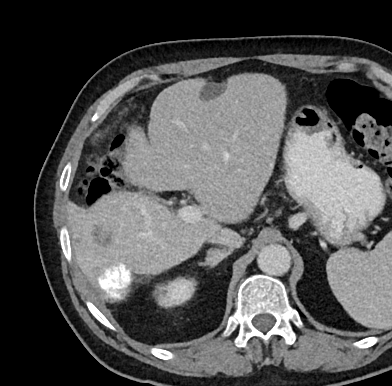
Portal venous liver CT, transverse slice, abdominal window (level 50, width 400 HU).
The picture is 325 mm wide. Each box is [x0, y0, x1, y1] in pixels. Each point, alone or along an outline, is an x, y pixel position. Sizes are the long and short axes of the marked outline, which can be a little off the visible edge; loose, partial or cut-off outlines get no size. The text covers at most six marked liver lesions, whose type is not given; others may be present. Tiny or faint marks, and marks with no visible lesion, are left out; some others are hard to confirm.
On this image: Three focal liver lesions are marked on this slice. (1) Rounded hyperattenuating lesion in the right liver lobe, posteriorly, at (117, 280). This slice passes near its lower end. (2) Oval hypoattenuating lesion, 22 by 15 mm, in the left liver lobe, subcapsular, outline 208,81 213,81 221,84 224,87 224,90 215,98 204,100 200,97 200,91. (3) 20 by 14 mm ovoid hypoattenuating, poorly enhancing lesion in the right hepatic lobe, outline 97,225 101,226 104,230 110,234 111,242 108,245 102,246 94,241 92,231 94,227. Lesion 1's attenuation is about 230 HU; the adjacent liver is about 95 HU. It is heterogeneous.
Impression: Three liver lesions in both lobes on this slice.